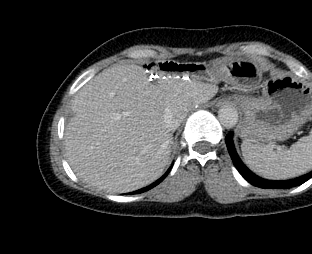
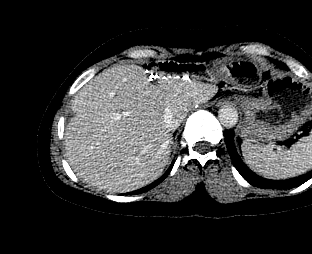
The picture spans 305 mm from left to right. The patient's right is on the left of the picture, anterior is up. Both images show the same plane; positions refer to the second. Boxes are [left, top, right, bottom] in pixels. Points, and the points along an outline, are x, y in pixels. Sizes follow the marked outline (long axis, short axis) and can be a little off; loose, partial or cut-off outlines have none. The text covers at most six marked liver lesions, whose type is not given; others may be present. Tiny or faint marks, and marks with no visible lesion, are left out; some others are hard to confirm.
Liver CT, portal venous phase, transverse slice, soft-tissue window, then liver window.
Description: There is a hypoattenuating lesion in the right liver lobe. It is larger on the slices above. It lies at (71, 113).
IMPRESSION: Hypoattenuating lesion in the right liver lobe.